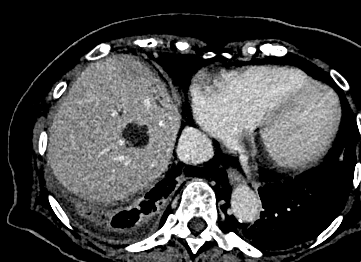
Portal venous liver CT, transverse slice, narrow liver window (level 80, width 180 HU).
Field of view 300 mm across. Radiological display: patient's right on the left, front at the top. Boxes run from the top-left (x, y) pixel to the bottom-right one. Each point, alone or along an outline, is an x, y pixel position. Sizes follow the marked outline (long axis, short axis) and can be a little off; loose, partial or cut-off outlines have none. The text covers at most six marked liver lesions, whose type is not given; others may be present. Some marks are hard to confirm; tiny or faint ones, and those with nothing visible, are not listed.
- Findings: Rounded hypoattenuating lesion in the liver, about 22 by 19 mm.
- Appearance: It measures about 10 HU against about 90 HU in the liver around it. It is well defined.
- Position: Its bounding box is (123, 123) to (147, 147).
- Impression: Rounded hypoattenuating lesion, 2.2 cm, in the liver.